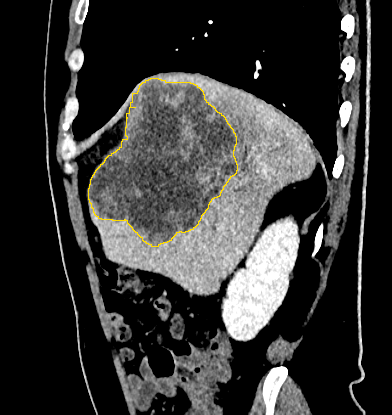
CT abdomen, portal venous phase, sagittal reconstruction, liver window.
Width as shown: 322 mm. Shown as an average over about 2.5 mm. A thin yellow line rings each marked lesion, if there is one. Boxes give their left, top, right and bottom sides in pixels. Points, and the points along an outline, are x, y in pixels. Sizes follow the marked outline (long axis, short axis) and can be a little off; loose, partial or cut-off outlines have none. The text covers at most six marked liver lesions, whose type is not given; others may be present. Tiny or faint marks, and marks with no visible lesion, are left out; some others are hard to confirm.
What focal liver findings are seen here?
This plane shows a poorly enhancing, hypoattenuating lesion mostly in the right hepatic lobe, about 137 by 117 mm.
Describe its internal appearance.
Its attenuation is about 35 HU; the adjacent liver is about 85 HU.